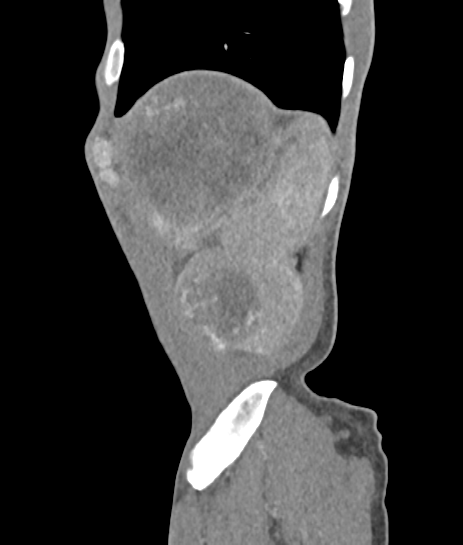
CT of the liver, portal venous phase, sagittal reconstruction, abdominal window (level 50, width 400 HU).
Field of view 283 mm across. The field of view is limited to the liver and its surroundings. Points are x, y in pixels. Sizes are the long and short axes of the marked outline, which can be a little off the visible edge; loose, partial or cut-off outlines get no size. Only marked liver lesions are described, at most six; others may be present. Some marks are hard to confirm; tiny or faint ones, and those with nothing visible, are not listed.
- Findings: This plane shows at least two marked liver lesions. (1) Large poorly enhancing, hypoattenuating mass in the right liver lobe, subcapsular, at (202, 144). (2) Hypoattenuating mass in the right liver lobe, at (224, 312).
- Appearance: Lesion 1 is hypoattenuating to the liver parenchyma by about 40 HU (45 versus 85 HU).
- Impression: Multiple liver lesions in the right lobe.